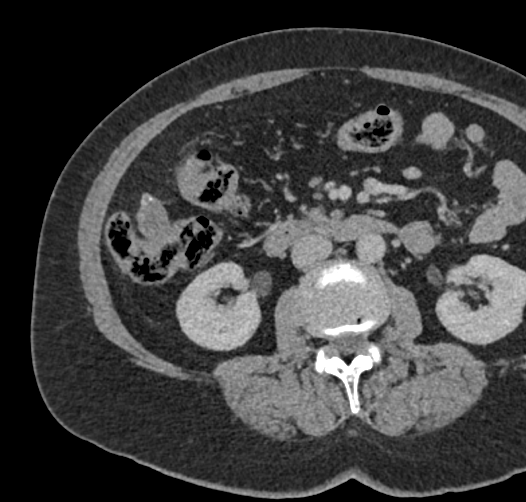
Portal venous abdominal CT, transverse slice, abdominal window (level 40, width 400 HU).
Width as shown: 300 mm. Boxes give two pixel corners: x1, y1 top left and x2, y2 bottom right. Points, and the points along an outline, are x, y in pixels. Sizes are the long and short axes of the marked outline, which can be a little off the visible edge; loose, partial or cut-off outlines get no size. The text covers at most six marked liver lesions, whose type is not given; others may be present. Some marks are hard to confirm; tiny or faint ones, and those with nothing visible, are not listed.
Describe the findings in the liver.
There is a focal lesion in the right hepatic lobe.
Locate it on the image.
It lies at (156, 217).